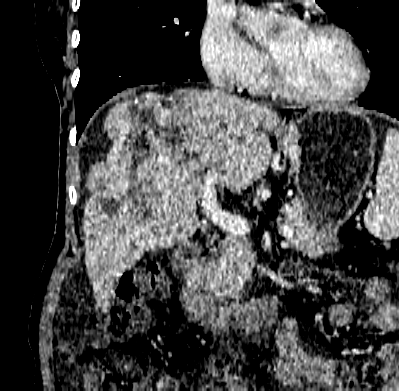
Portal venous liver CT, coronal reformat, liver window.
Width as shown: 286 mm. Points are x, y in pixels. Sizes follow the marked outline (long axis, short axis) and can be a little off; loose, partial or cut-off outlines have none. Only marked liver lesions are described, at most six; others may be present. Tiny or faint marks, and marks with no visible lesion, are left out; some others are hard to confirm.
Findings: This plane shows a large hypoattenuating mass lesion mostly in the right hepatic lobe. It measures about 65 HU against about 90 HU in the liver around it. It is partially enhancing, ranging from about 25 to 95 HU. Its outline is notched, as when neighboring lesions touch. It lies at (165, 126).
IMPRESSION: Large hypoattenuating mass lesion mostly in the right hepatic lobe on this plane.